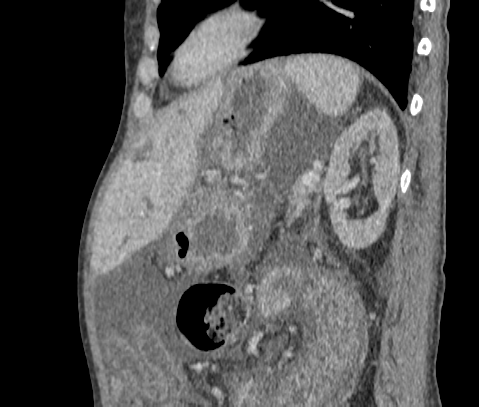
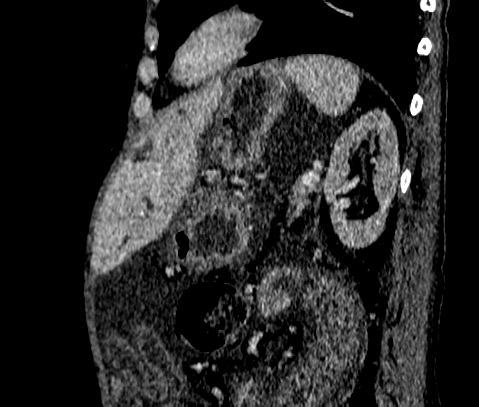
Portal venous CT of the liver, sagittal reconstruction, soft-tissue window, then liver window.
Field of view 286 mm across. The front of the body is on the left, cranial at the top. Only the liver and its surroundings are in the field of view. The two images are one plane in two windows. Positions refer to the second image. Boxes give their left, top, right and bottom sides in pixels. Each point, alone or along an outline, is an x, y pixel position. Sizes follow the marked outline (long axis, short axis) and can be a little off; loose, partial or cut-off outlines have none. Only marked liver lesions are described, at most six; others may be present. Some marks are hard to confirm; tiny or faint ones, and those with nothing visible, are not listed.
An oval hypoattenuating focal lesion is seen in the left lobe; it measures about 1.4 x 0.8 cm on this plane. It is hypoattenuating to the liver parenchyma by about 60 HU (40 versus 100 HU). Its edge follows (143, 144) (148, 144) (149, 146) (149, 150) (144, 160) (132, 160) (132, 154) (135, 149).